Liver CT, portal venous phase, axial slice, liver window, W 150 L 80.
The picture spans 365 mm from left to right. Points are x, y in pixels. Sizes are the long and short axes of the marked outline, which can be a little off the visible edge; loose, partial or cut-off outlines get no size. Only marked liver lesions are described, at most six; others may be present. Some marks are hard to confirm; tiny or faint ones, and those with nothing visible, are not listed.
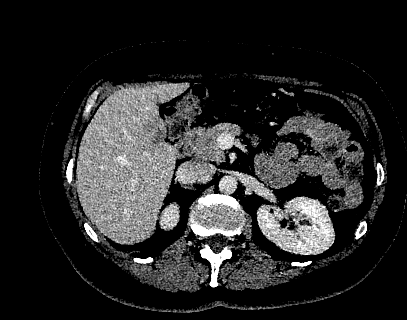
Description: This slice shows a hypoattenuating lesion in the liver. Location on the image: (159, 137).
Conclusion: Hypoattenuating lesion in the liver.